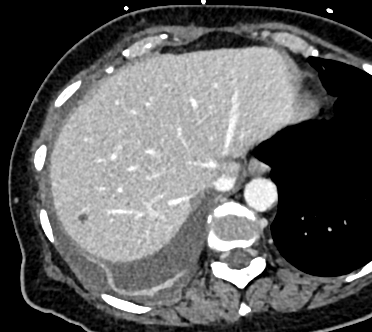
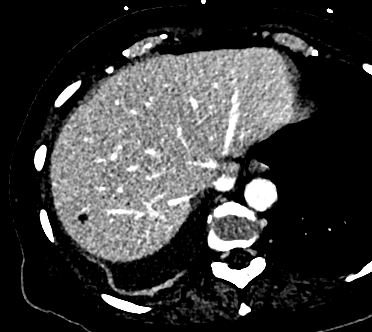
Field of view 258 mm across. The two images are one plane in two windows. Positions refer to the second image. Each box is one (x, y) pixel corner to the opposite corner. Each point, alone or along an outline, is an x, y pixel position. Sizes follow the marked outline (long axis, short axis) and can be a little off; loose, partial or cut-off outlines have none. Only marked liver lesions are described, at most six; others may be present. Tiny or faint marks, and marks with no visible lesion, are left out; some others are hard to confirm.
CT of the liver with intravenous contrast, portal venous phase, axial image, shown in an abdominal window and a narrow liver window.
On this image: This slice shows a hypoattenuating lesion in the right hepatic lobe, about 6 mm. It is too small to characterize. Position: (79, 214) to (87, 222).
Impression: Hypoattenuating lesion in the right hepatic lobe, 6 mm on this slice.